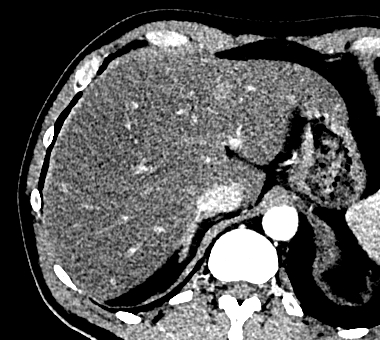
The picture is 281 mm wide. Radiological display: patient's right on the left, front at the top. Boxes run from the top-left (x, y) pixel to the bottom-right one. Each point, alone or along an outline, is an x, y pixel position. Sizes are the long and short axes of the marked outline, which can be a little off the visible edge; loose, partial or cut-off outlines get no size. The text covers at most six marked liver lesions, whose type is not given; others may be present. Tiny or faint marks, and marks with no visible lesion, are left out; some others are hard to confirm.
CT of the upper abdomen, axial image, liver window.
Description: A rounded lesion is seen in the left hepatic lobe; it measures about 13 x 12 mm on this slice. Outline: 219,84 224,84 227,86 229,91 227,97 223,98 213,95 213,90.
Summary: Rounded lesion in the left hepatic lobe, up to 1.3 cm here.